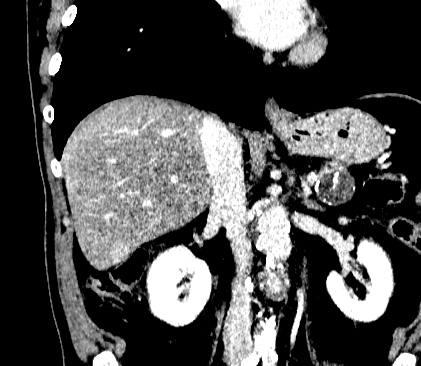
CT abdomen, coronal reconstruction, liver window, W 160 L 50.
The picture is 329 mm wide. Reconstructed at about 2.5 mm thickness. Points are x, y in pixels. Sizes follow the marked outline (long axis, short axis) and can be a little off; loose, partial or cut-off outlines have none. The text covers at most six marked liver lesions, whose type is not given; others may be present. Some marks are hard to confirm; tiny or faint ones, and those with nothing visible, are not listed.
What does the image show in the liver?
There is a hyperattenuating lesion in the right liver lobe, subcapsular.
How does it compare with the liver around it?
It is hyperattenuating to the liver parenchyma by about 20 HU (95 versus 75 HU).
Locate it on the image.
Location on the image: (118, 255).